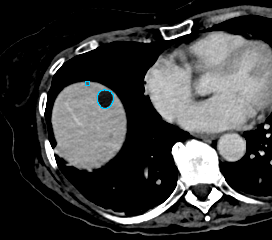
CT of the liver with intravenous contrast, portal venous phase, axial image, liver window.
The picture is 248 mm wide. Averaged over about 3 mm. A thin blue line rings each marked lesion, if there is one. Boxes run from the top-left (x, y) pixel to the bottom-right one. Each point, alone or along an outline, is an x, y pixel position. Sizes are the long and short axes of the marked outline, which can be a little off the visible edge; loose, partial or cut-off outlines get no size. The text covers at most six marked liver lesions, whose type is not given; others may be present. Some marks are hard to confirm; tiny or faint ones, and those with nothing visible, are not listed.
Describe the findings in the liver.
This slice shows two marked liver lesions. (1) 16 x 14 mm round hypoattenuating lesion in the right liver lobe, at (105, 98). (2) Hypoattenuating lesion, 3 mm, in the right hepatic lobe, toward the front, at (87, 83). At this size, lesion 2 is too small to characterize.
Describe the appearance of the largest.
Lesion 1's attenuation is about 5 HU; the adjacent liver is about 110 HU. Its margin is well defined.